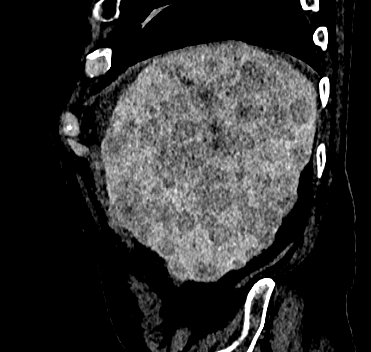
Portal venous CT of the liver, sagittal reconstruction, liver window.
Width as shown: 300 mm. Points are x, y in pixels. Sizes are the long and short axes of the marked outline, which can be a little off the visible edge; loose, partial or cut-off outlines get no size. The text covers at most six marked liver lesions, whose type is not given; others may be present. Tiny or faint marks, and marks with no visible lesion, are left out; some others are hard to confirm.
Description: There are at least eight marked areas on this plane; they are parts of at least two liver lesions. (1a) Large hypoattenuating part, in the right lobe, at (254, 88). (1b) Hypoattenuating part, 3.3 x 1.6 cm, in the right lobe, anteriorly, at (113, 145). (1c) Rounded hypoattenuating part, 1.6 x 1.4 cm, in the right lobe, toward the back, at (301, 153). (2) Ovoid hypoattenuating focal lesion, 1.8 x 1.2 cm, in the right liver lobe, at (202, 270). (1d) Slightly hypoattenuating part in the right lobe, subcapsular, at (178, 273). (1e) Hypoattenuating part in the right lobe, at (187, 82). Part 1a is hypoattenuating to the liver parenchyma by about 20 HU (70 versus 90 HU). Its outline is notched, as when neighboring lesions touch.
Conclusion: Multiple liver lesions in the right lobe. All are hypoattenuating to the liver.